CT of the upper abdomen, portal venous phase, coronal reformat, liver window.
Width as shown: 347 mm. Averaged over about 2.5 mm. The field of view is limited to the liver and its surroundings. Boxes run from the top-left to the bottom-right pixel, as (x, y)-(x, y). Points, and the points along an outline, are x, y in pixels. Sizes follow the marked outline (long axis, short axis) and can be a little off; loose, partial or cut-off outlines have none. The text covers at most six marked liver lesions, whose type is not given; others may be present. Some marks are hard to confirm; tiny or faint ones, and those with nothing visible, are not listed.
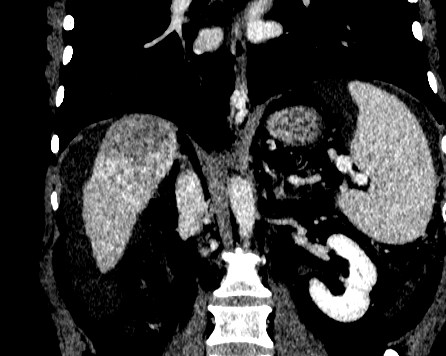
- Findings: A hypoattenuating mass lesion is seen in the right liver lobe, abutting the liver capsule; it measures about 57 x 48 mm on this plane.
- Appearance: Its attenuation is about 85 HU; the adjacent liver is about 110 HU.
- Position: Its outline runs through (139, 114) (160, 118) (167, 123) (171, 129) (172, 139) (169, 145) (169, 151) (163, 156) (157, 155) (155, 157) (156, 164) (151, 170) (152, 175) (147, 171) (138, 168) (129, 168) (122, 164) (109, 164) (102, 153) (103, 144) (113, 127) (123, 118) (138, 116).
- Impression: Hypoattenuating mass lesion in the right liver lobe, 5.7 cm on this plane.